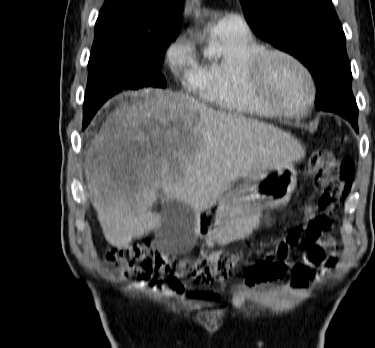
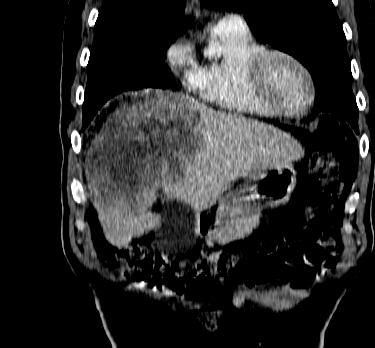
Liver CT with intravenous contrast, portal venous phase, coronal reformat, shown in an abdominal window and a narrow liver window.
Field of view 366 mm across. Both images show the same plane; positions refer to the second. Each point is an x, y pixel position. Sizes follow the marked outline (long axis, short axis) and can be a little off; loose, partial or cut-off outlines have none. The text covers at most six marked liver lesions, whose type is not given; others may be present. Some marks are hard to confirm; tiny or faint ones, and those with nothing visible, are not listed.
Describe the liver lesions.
There is a large lobulated hypoattenuating, poorly enhancing mass mainly in the right lobe, subcapsular.
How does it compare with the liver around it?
It is hypoattenuating to the liver parenchyma by about 45 HU (45 versus 90 HU). Its outline is notched, as when neighboring lesions touch.
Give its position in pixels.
It lies at (148, 146).